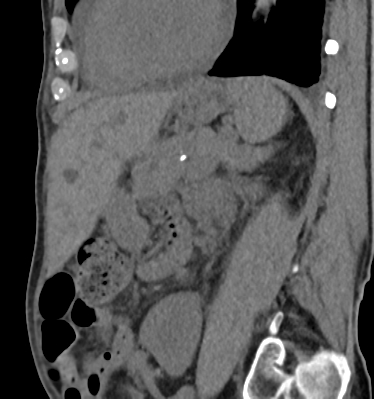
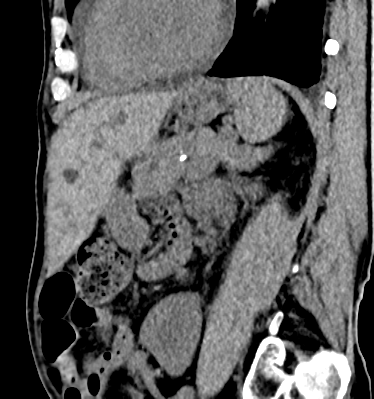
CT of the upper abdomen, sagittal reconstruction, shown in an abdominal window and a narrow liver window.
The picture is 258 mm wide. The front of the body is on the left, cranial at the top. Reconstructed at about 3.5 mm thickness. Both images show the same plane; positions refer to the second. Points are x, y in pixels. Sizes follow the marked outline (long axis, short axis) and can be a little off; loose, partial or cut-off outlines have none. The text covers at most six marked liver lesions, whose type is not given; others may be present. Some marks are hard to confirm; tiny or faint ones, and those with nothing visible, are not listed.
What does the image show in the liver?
There is a hypoattenuating lesion in the left liver lobe, measuring about 1.2 x 1.1 cm.
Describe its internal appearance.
It is hypoattenuating to the liver parenchyma by about 45 HU (15 versus 60 HU).
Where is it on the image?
It lies at (70, 175).